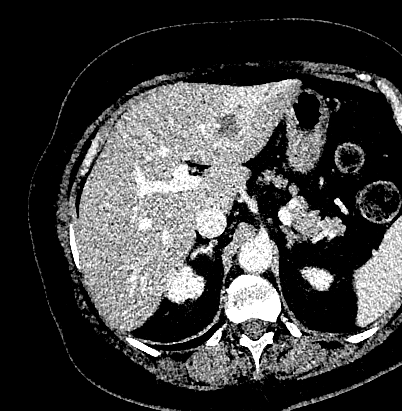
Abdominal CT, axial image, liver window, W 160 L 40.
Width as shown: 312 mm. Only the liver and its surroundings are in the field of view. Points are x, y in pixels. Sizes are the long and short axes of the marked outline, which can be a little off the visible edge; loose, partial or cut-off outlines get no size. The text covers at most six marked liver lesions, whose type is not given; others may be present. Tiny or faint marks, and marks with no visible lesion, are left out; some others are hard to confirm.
A hypoattenuating lesion is seen in the left hepatic lobe; it measures about 20 by 19 mm on this slice. Its attenuation is about 40 HU; the adjacent liver is about 80 HU.